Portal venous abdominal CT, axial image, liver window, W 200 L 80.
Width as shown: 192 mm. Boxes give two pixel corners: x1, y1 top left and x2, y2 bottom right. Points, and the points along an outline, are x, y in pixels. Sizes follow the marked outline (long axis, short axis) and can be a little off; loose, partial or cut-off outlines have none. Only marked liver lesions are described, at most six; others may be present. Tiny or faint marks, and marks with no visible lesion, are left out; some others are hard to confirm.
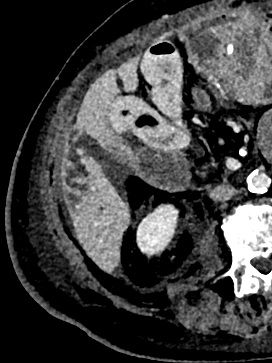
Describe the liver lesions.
This slice shows a hypoattenuating mass in the right liver lobe, about 41 by 18 mm.
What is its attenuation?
It measures about 50 HU against about 100 HU in the liver around it. It enhances only in part, measuring from about 20 to 100 HU.
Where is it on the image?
Its bounding box is x1=64 y1=150 x2=89 y2=207.